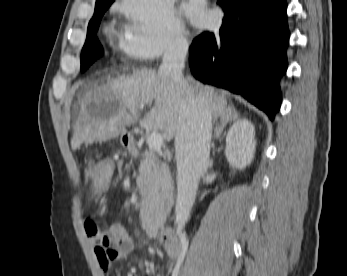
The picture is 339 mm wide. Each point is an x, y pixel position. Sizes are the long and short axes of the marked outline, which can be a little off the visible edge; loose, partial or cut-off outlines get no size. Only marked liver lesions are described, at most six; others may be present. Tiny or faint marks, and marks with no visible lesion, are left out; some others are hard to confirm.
CT of the liver, portal venous phase, sagittal reformatted image, soft-tissue window.
Findings: A rounded hypoattenuating mass lesion is seen in the left lobe; it measures about 39 x 35 mm on this plane. It is hypoattenuating to the liver parenchyma by about 45 HU (30 versus 75 HU).
IMPRESSION: Rounded hypoattenuating mass lesion, 3.9 cm, in the left lobe.